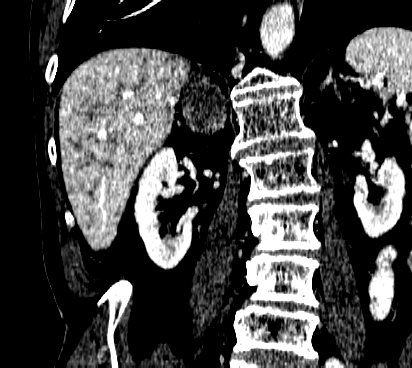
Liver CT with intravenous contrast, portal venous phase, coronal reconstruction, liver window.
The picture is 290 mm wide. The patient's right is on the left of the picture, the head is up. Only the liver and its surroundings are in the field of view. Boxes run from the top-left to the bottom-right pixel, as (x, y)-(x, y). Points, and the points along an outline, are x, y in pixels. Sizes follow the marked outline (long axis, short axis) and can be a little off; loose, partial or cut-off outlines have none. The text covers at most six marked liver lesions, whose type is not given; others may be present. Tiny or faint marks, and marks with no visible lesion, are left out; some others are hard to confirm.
Lesion in the right lobe. It lies at (86, 156).